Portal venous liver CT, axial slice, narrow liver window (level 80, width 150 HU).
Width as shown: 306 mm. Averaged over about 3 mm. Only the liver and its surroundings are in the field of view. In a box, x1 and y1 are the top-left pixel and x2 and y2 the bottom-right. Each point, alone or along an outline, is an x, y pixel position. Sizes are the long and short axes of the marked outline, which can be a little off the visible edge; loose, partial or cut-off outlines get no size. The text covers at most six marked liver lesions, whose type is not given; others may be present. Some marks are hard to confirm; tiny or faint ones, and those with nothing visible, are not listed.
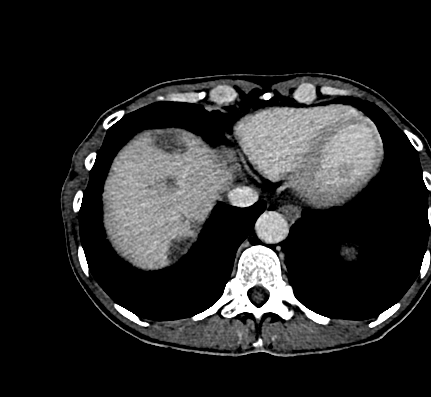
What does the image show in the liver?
This slice shows four marked areas, which belong to two liver lesions. (1a) Poorly enhancing, hypoattenuating part in the liver, subcapsular, at (171, 142). This slice passes near its upper end. (2a) Hypoattenuating, poorly enhancing part, in the right lobe, toward the back, at (179, 248). It is larger on the slices below. (1b) Hypoattenuating part in the right lobe, at (169, 183). This slice passes near its upper end. (2b) Hypoattenuating, poorly enhancing part, in the right hepatic lobe, at (196, 226). It is larger on the slices below.
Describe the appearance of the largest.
Part 1a measures about 50 HU against about 95 HU in the liver around it.